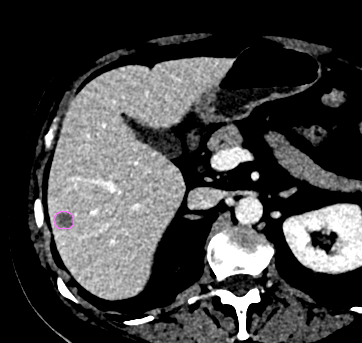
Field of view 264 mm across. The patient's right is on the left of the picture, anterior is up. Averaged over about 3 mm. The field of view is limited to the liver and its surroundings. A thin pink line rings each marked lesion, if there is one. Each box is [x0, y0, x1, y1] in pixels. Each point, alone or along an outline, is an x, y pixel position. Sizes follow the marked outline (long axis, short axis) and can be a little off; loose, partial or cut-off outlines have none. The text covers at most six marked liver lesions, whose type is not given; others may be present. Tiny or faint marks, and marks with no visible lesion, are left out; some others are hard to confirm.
Liver CT with intravenous contrast, portal venous phase, axial image, narrow liver window (level 80, width 150 HU).
Description: There is a hypoattenuating, poorly enhancing lesion in the right lobe, measuring about 14 x 12 mm. It is hypoattenuating to the liver parenchyma by about 50 HU (60 versus 110 HU).
IMPRESSION: Hypoattenuating, poorly enhancing lesion in the right lobe, 1.4 cm on this slice.